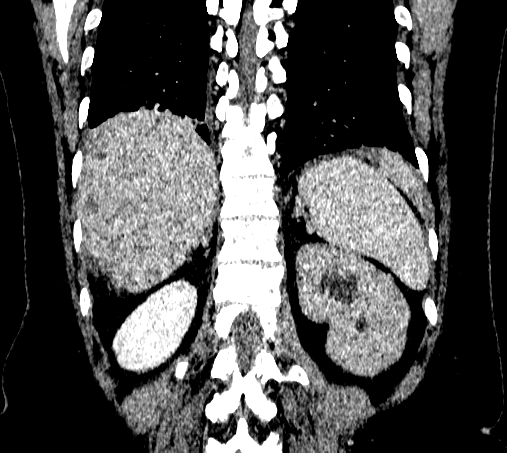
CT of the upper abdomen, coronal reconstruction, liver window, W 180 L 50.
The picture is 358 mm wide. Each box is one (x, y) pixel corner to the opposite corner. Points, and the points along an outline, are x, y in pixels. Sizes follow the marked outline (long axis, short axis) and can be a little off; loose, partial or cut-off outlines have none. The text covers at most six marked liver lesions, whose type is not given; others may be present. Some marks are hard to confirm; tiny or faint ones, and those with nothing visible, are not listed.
This plane shows at least five marked areas, which belong to at least four liver lesions. (1a) Hypoattenuating part in the right lobe, at (111, 244). (2) Hypoattenuating lesion, 12 x 10 mm, in the right liver lobe, within (85, 197) to (101, 211). (1b) Slightly hypoattenuating part in the right lobe, at (110, 265). (3) Hypoattenuating lesion, in the right lobe, at (97, 153). (4) 6 mm hypoattenuating focal lesion in the right lobe, within (152, 270) to (160, 278). Lesion 4 is too small to characterize. Part 1a is hypoattenuating to the liver parenchyma by about 20 HU (55 versus 75 HU).